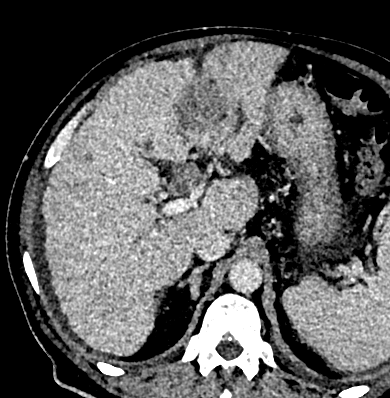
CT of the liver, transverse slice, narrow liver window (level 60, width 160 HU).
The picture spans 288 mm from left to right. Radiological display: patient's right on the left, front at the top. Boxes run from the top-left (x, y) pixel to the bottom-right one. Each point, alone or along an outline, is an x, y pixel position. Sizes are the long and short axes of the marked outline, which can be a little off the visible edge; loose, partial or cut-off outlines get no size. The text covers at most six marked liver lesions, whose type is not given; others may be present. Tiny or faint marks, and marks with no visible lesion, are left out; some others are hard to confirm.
Two marked liver lesions are seen on this slice. (1) Large hypoattenuating mass lesion in the left hepatic lobe, at (206, 109). (2) Hypoattenuating focal lesion in the liver, at (147, 147). Lesion 1's attenuation is about 60 HU; the adjacent liver is about 85 HU.